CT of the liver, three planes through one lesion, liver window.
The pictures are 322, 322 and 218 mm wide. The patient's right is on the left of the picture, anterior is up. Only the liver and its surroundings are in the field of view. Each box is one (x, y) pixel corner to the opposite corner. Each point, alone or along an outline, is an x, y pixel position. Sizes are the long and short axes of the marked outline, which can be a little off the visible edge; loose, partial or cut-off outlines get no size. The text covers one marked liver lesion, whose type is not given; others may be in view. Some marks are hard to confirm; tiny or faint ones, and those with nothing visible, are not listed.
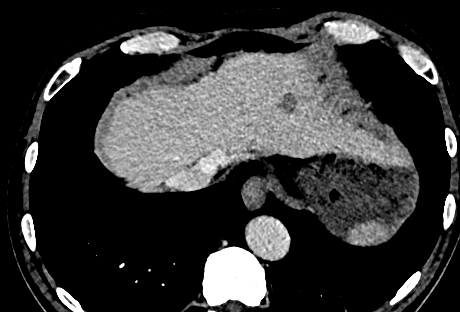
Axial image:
A rounded hypoattenuating lesion is seen in the left lobe; it measures about 14 x 12 mm on this slice. It is hypoattenuating to the liver parenchyma by about 35 HU (65 versus 100 HU). Position: (279, 94) to (295, 112).
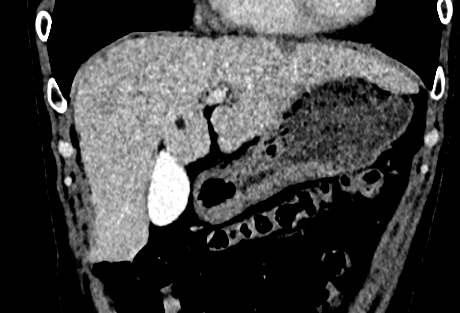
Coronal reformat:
12 x 10 mm. Position: (279, 40) to (295, 53).
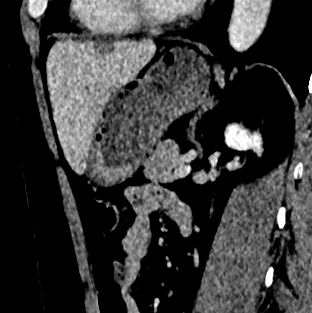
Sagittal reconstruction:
15 x 11 mm. Location on the image: (94, 40) to (113, 53).
Impression: The lesion has a longest axial diameter of 14 mm over all slices, spans 10 mm from top to bottom and holds about 0.86 mL.